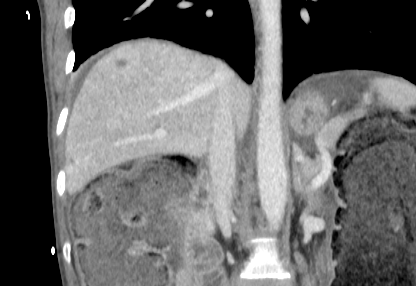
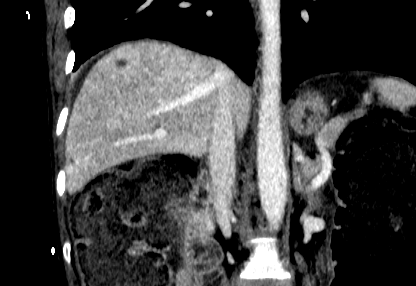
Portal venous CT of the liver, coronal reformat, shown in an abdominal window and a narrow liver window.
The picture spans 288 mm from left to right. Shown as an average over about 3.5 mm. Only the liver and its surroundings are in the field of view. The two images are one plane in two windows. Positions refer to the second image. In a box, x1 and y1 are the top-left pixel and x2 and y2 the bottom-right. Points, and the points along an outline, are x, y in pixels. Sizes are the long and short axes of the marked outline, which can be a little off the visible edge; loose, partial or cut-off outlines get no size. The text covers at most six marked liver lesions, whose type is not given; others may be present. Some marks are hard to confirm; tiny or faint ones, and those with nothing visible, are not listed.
{"findings": "There is a hypoattenuating focal lesion in the right liver lobe, measuring about 8 mm. At this size it is too small to characterize.", "position": "Its bounding box is x1=115 y1=58 x2=126 y2=67.", "impression": "Hypoattenuating focal lesion in the right liver lobe, 8 mm on this plane."}